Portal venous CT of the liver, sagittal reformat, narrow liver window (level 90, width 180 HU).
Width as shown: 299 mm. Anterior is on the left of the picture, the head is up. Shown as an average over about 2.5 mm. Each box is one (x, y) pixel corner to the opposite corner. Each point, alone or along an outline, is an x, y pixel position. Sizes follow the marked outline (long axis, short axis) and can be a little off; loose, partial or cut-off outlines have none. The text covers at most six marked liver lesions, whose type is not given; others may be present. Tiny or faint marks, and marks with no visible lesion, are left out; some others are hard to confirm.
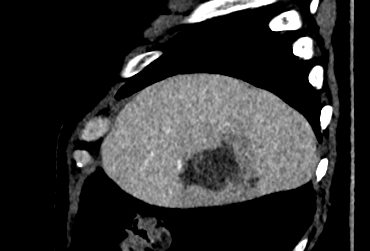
{"findings": "Large hypoattenuating lesion in the right hepatic lobe.", "appearance": "It measures about 45 HU against about 95 HU in the liver around it. It is partially enhancing, ranging from about 25 to 90 HU.", "position": "(224, 171).", "impression": "Large hypoattenuating lesion in the right hepatic lobe on this plane."}